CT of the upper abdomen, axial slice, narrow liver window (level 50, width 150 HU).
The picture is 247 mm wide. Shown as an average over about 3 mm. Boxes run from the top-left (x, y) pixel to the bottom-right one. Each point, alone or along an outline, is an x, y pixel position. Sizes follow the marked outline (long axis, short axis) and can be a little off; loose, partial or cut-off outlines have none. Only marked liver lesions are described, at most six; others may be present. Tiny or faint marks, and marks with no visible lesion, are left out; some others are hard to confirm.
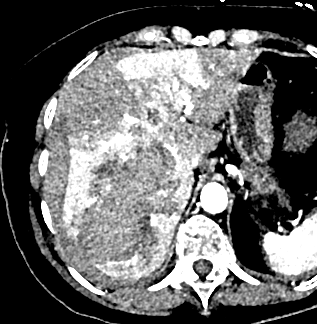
At least two marked liver lesions are seen on this slice. (1) 10.5 x 6.3 cm hypoattenuating mass lesion mainly in the right lobe, within (77, 143) to (176, 262). (2) Hypoattenuating lesion, 1.3 x 1.1 cm, in the liver, within (147, 109) to (160, 124). Lesion 1's attenuation is about 70 HU; the adjacent liver is about 100 HU.